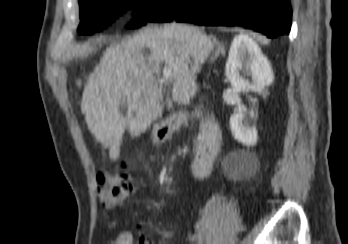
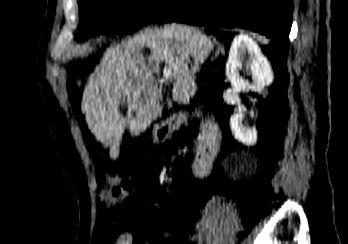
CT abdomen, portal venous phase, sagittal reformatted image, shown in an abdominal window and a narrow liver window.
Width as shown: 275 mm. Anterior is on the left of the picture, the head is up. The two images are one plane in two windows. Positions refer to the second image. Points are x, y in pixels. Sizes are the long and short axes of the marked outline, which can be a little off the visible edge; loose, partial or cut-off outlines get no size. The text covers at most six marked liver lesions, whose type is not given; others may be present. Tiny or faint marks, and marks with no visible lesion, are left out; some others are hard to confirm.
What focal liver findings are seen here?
There is a mildly hypoattenuating mass in the liver.
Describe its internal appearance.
It is hypoattenuating to the liver parenchyma by about 15 HU (75 versus 90 HU).
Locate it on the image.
Position: (140, 90).